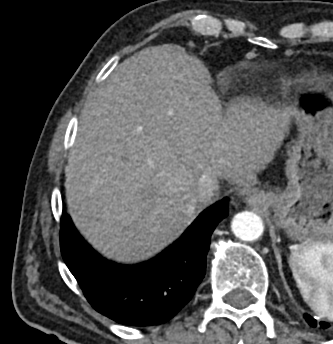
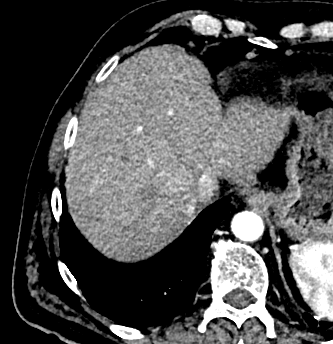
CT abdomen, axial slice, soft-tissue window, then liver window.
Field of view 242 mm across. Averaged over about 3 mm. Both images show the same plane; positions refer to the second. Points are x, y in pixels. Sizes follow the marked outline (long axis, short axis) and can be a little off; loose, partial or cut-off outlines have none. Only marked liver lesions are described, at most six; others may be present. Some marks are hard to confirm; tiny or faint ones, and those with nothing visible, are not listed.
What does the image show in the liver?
A round hypoattenuating focal lesion is seen in the right hepatic lobe. This slice passes near its upper end.
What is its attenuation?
Its attenuation is about 50 HU; the adjacent liver is about 70 HU.
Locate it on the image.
Position: (150, 194).